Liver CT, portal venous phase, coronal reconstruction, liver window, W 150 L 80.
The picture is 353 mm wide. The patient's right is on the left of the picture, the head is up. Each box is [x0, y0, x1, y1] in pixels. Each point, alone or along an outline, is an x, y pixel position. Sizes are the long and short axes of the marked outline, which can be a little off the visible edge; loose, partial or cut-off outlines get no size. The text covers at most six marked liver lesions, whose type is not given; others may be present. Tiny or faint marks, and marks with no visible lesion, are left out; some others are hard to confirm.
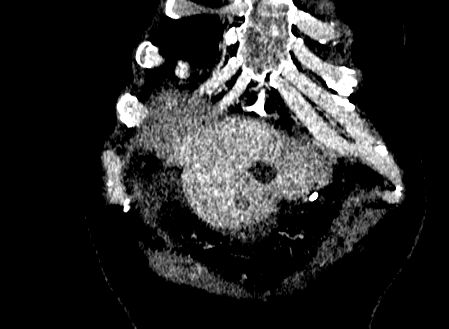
Findings: This plane shows three marked liver lesions. (1) Oval hypoattenuating lesion, 21 x 16 mm, in the left hepatic lobe, outline 258,162 267,164 273,169 275,172 275,176 272,181 263,184 262,182 259,182 254,179 251,175 251,167 253,164. (2) 12 x 10 mm hypoattenuating focal lesion in the left hepatic lobe, outline 237,196 245,197 248,204 246,208 236,207 235,199. (3) Hypoattenuating focal lesion in the left liver lobe, at (293, 185). This plane passes near its edge. Lesion 1 is hypoattenuating to the liver parenchyma by about 70 HU (20 versus 90 HU). It is well defined.
IMPRESSION: Three liver lesions in the left lobe, the largest 2.1 cm on this plane. All are hypoattenuating to the liver.